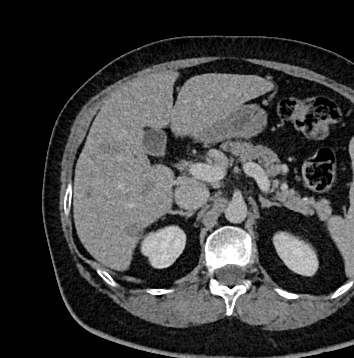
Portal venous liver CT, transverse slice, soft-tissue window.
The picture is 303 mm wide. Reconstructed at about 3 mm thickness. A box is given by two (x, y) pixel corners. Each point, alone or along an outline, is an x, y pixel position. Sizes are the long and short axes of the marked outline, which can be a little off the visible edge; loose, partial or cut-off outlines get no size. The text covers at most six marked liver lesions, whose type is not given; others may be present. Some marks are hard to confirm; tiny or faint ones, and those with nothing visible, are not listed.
This slice shows four marked liver lesions. (1) Hypoattenuating lesion in the right liver lobe, at (104, 148). (2) Hypoattenuating focal lesion, 1.3 x 1.1 cm, in the right liver lobe, toward the back, within (125, 224)-(139, 236). (3) Ovoid hypoattenuating lesion, 1.3 x 0.8 cm, in the right hepatic lobe, within (142, 181)-(154, 193). (4) Hypoattenuating focal lesion, 0.7 cm, in the right liver lobe, within (85, 190)-(91, 197). Lesion 4 is too small to characterize. Lesion 1's attenuation is about 50 HU; the adjacent liver is about 80 HU.